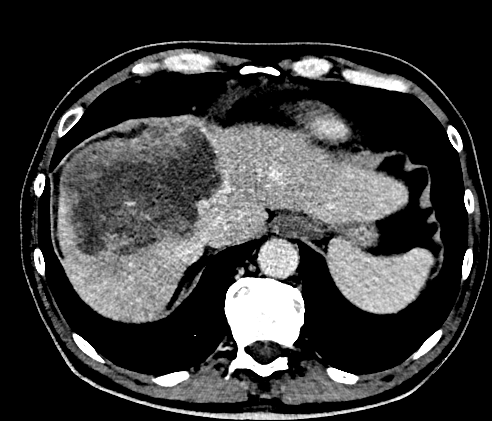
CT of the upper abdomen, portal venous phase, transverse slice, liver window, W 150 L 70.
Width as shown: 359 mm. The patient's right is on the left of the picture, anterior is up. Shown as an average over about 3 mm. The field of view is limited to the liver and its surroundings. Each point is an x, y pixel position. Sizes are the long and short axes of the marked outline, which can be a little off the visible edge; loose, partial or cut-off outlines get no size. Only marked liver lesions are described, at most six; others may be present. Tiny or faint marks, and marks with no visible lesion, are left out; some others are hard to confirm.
This slice shows a hypoattenuating, poorly enhancing mass lesion mainly in the right lobe, about 125 x 96 mm. It is hypoattenuating to the liver parenchyma by about 50 HU (40 versus 90 HU).